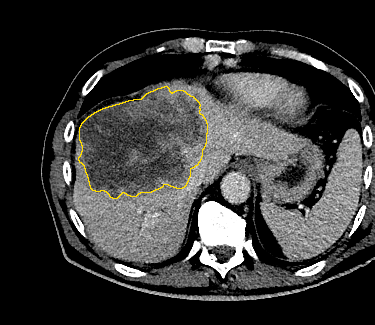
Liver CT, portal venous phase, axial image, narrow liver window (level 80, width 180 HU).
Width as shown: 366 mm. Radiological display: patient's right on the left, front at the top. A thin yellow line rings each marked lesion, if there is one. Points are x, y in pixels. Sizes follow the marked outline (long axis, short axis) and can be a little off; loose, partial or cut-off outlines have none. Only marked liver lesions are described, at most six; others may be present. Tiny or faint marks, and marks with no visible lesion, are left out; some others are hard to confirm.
Description: A hypoattenuating, poorly enhancing lesion is seen mostly in the right hepatic lobe; it measures about 133 by 102 mm on this slice. It measures about 45 HU against about 90 HU in the liver around it.
IMPRESSION: Hypoattenuating, poorly enhancing lesion mostly in the right hepatic lobe, up to 13.3 cm here.